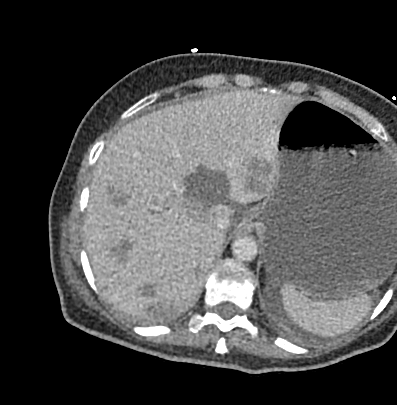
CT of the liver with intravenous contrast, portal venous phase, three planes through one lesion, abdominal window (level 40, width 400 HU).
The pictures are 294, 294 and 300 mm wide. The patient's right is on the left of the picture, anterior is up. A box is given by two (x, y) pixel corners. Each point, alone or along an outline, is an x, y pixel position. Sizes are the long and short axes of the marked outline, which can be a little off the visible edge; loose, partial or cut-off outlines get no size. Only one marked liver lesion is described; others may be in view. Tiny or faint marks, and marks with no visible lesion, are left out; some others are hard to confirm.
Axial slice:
There is an ovoid hypoattenuating, poorly enhancing lesion mostly in the left hepatic lobe, measuring about 29 x 22 mm. Its attenuation is about 55 HU; the adjacent liver is about 105 HU. Location on the image: (244, 157)-(272, 194).
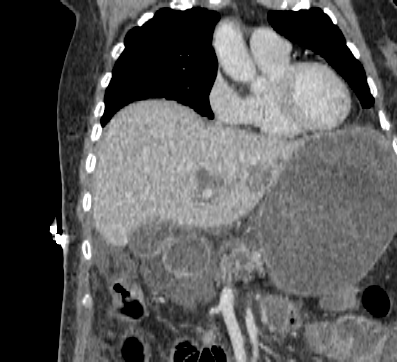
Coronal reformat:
25 x 20 mm. Its bounding box is (244, 162)-(272, 191).
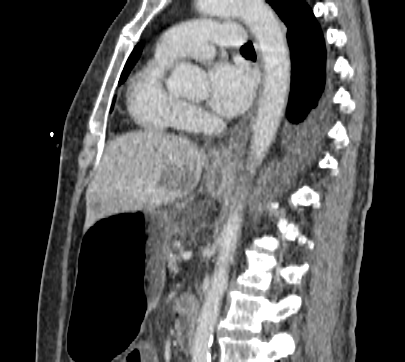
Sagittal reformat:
28 x 21 mm. Position: (158, 162)-(194, 191).
Impression: The lesion spans 22 mm transverse, 28 mm anteroposterior and 22 mm craniocaudal, volume about 7.6 mL.